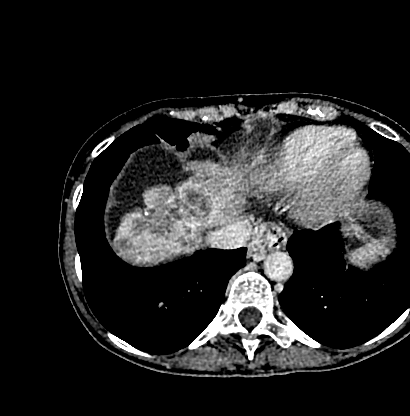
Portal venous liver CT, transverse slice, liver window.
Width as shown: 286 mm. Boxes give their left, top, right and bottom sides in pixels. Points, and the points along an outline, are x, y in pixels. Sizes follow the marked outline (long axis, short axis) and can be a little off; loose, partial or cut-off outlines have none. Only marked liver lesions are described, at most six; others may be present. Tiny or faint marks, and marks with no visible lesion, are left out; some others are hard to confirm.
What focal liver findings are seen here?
A slightly hypoattenuating mass is seen in the liver; it measures about 56 x 46 mm on this slice.
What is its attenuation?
Its attenuation is about 90 HU; the adjacent liver is about 105 HU. It shows heterogeneous contrast enhancement, from about 55 to 130 HU.
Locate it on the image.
Its bounding box is left=136, top=176, right=212, bottom=245.